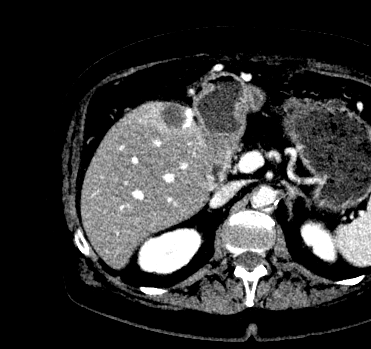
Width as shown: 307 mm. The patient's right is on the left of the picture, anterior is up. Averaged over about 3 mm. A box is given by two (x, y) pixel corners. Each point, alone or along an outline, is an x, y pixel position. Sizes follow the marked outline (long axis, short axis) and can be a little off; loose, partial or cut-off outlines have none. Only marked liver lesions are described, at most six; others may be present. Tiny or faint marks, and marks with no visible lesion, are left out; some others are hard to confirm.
Abdominal CT, axial image, liver window.
On this image: This slice shows a hypoattenuating lesion in the liver. Its attenuation is about 40 HU; the adjacent liver is about 95 HU. Position: (174, 115).
Impression: Hypoattenuating lesion in the liver on this slice.